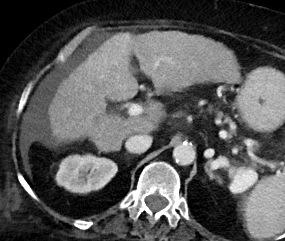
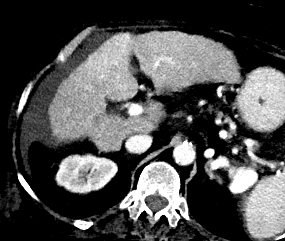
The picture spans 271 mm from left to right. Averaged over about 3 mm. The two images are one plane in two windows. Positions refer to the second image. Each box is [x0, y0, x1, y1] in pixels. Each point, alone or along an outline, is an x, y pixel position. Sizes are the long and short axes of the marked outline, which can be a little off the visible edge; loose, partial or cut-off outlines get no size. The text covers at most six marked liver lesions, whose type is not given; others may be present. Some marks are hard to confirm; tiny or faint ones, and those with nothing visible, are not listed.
Portal venous liver CT, transverse slice, shown in an abdominal window and a narrow liver window.
FINDINGS: Faintly hyperattenuating mass lesion in the liver. It is larger on the slices above. It is hyperattenuating to the liver parenchyma by about 15 HU (105 versus 90 HU). Location on the image: (114, 47).
Summary: Faintly hyperattenuating mass lesion in the liver on this slice.